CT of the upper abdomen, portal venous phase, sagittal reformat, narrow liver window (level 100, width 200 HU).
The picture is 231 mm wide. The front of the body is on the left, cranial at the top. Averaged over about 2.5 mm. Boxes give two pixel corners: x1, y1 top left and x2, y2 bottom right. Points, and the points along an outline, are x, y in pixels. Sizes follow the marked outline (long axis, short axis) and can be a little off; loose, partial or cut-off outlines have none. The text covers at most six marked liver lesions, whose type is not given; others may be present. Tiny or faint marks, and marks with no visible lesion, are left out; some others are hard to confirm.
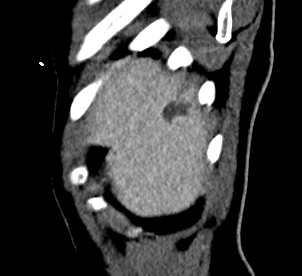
- Findings: An ovoid hypoattenuating, poorly enhancing lesion is seen in the right liver lobe; it measures about 2.0 x 1.4 cm on this plane.
- Appearance: It is hypoattenuating to the liver parenchyma by about 60 HU (55 versus 115 HU). It is well defined.
- Position: Its edge follows 170,102 185,104 187,111 186,114 179,115 178,117 168,122 163,117 163,111 167,104.
- Impression: Ovoid hypoattenuating, poorly enhancing lesion, 2.0 cm, in the right liver lobe.